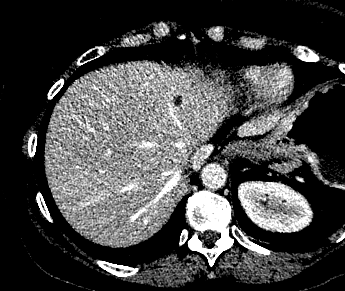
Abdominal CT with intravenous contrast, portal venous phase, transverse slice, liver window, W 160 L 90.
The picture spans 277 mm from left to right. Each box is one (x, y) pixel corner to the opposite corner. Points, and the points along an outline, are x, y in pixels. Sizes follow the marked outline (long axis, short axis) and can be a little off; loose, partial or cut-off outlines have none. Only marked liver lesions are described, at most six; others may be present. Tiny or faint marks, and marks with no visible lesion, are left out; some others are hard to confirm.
On this image: This slice shows a hypoattenuating focal lesion in the liver, about 8 x 6 mm. At this size it is too small to characterize. Outline: 177,96 180,96 181,99 180,103 177,105 174,102 175,97.
IMPRESSION: Hypoattenuating focal lesion in the liver, 8 mm on this slice.